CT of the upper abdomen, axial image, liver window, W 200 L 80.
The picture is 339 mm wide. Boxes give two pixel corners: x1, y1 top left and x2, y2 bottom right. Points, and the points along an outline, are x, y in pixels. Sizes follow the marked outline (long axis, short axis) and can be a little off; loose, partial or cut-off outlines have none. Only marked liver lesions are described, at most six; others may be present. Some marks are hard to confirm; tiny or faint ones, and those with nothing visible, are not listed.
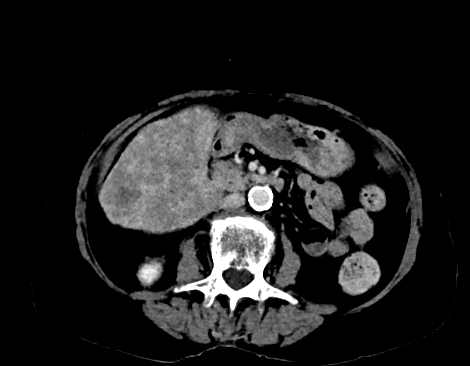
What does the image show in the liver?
Large mass lesion mostly in the right hepatic lobe.
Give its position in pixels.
Position: (155, 183).